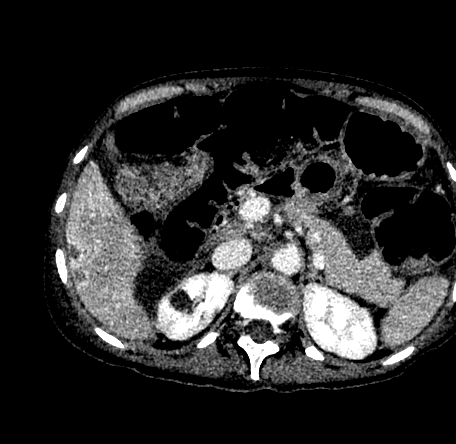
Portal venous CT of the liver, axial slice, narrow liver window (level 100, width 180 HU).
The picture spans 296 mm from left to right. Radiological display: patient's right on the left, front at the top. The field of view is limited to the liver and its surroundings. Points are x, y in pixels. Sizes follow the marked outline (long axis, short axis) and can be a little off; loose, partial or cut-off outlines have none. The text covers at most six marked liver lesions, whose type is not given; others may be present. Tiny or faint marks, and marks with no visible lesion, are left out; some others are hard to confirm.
- Findings: A hypoattenuating lesion is seen in the right lobe; it measures about 7 mm on this slice. It is too small to characterize.
- Position: (74, 253).
- Impression: Hypoattenuating lesion, 7 mm, in the right lobe.